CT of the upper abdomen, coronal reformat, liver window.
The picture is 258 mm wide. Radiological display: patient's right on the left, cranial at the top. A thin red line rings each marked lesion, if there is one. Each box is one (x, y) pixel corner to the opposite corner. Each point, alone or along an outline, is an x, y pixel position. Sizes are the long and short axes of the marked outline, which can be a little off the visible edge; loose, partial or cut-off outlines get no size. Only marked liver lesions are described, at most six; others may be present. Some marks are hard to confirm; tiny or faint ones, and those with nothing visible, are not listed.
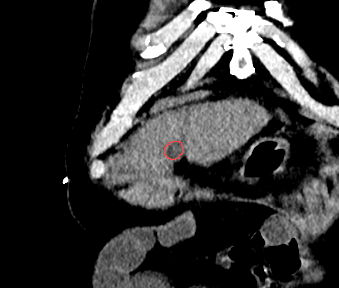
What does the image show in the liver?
Lesion in the left hepatic lobe, about 14 x 12 mm.